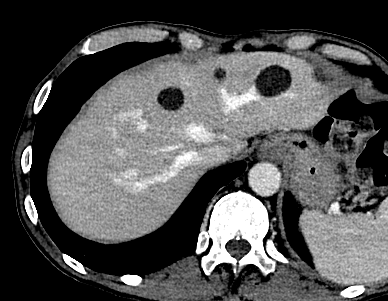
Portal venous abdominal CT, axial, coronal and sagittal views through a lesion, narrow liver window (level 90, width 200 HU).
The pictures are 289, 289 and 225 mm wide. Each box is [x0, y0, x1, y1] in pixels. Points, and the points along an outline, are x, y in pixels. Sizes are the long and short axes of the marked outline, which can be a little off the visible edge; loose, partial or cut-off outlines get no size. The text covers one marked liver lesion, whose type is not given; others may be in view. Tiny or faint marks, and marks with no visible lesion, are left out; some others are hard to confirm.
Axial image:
There is a round hypoattenuating lesion in the liver, measuring about 1.8 x 1.7 cm. It measures about 5 HU against about 110 HU in the liver around it. It is well defined. Its outline runs through 167,88 176,88 181,92 182,102 175,109 165,108 159,102 160,93.
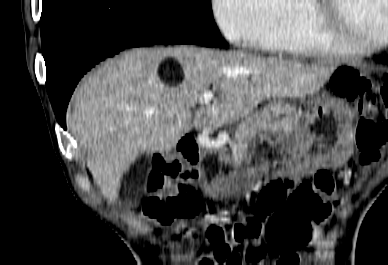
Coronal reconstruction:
2.4 x 1.8 cm. Its edge follows 165,57 176,57 177,63 181,67 182,79 181,83 179,83 178,86 166,86 166,84 163,83 163,80 160,79 159,67.
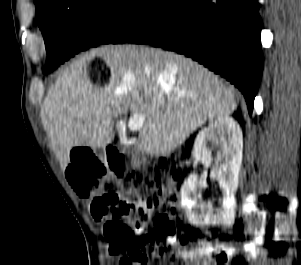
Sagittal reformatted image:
2.4 x 1.7 cm. Outline: 92,57 103,57 104,63 108,67 109,79 106,86 95,86 95,84 92,83 92,80 89,79 88,67.
Summary: The lesion is 1.8 x 1.6 x 2.2 cm in extent (transverse x anteroposterior x craniocaudal), about 3.7 mL.